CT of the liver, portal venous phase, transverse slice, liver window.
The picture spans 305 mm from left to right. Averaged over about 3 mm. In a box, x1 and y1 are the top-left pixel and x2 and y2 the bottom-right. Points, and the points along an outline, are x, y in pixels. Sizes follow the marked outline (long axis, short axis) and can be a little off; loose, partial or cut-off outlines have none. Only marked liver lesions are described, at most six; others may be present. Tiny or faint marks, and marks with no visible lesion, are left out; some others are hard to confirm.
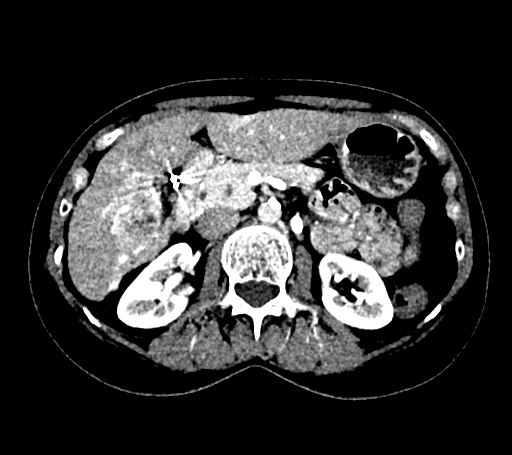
FINDINGS: This slice shows a mass lesion with heterogeneous enhancement in the right hepatic lobe. It ranges from about 70 to 160 HU. Position: (136, 212).
Conclusion: Mass lesion with heterogeneous enhancement in the right hepatic lobe.